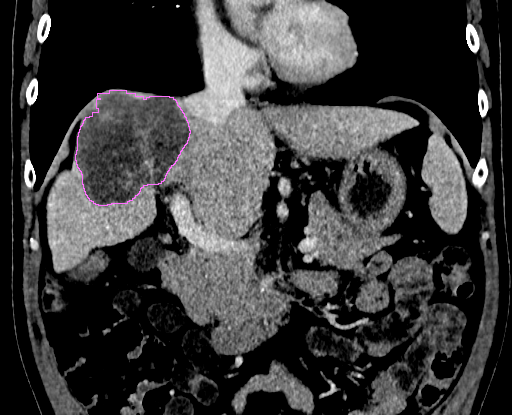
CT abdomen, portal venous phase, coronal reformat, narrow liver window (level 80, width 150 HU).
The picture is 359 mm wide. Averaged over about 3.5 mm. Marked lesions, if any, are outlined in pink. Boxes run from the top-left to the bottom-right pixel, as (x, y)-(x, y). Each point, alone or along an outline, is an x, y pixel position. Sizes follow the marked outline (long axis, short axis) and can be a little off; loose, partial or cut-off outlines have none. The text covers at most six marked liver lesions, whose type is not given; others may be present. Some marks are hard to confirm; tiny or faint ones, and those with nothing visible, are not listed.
{"findings": "There is a poorly enhancing, hypoattenuating lesion in the right hepatic lobe, subcapsular, measuring about 91 x 71 mm.", "appearance": "It measures about 45 HU against about 90 HU in the liver around it.", "impression": "Poorly enhancing, hypoattenuating lesion in the right hepatic lobe, 9.1 cm on this plane."}